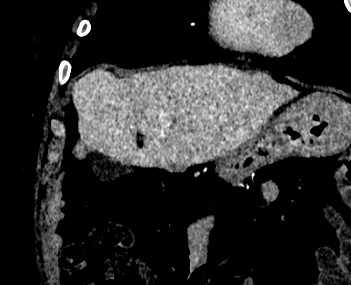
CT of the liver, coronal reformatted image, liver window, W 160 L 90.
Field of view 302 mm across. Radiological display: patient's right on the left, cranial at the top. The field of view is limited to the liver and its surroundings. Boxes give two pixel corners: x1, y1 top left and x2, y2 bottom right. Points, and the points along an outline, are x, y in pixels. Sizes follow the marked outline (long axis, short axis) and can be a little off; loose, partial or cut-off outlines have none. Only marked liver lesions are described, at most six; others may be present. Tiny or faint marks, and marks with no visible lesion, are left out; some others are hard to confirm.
Oval hypoattenuating lesion in the left hepatic lobe, subcapsular, about 13 by 7 mm. It measures about 70 HU against about 105 HU in the liver around it. Location on the image: x1=169 y1=163 x2=183 y2=170.